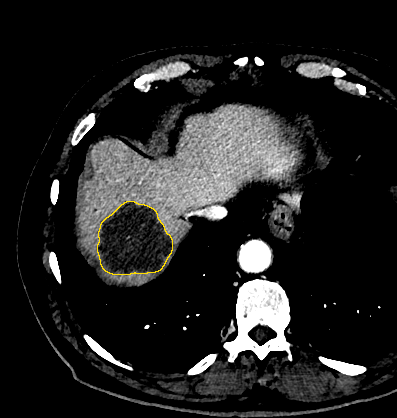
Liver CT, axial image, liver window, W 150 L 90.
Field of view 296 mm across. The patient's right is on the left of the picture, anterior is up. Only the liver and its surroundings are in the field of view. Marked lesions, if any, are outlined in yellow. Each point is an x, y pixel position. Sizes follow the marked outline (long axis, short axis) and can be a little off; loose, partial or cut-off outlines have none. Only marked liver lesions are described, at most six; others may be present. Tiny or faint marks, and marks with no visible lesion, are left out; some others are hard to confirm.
Description: Rounded hypoattenuating lesion in the right lobe, about 5.7 x 5.5 cm. It is hypoattenuating to the liver parenchyma by about 65 HU (30 versus 95 HU).
IMPRESSION: Rounded hypoattenuating lesion in the right lobe, 5.7 cm on this slice.